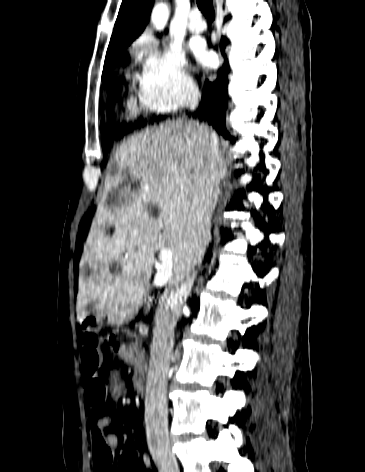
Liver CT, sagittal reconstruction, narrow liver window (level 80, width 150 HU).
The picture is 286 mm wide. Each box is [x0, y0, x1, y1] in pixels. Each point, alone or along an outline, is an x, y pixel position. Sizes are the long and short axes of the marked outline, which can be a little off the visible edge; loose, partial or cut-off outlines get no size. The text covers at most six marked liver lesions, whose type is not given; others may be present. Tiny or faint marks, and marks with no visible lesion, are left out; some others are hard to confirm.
There are at least six marked areas on this plane; they are parts of at least five liver lesions. (1) Hypoattenuating lesion in the left hepatic lobe, 37 x 26 mm overall, outline 112,163 117,163 119,169 122,169 123,166 129,166 136,178 140,181 139,191 133,194 132,201 127,203 126,206 119,206 118,208 108,208 104,203 108,189 115,184 117,180 117,176 110,173. (2) Hypoattenuating lesion, 14 x 12 mm, in the liver, outline 148,202 156,202 158,204 158,206 160,207 159,216 149,216 147,214 146,204. (3) Hypoattenuating lesion, in the left liver lobe, at (115, 268). This plane passes near its edge. (4a) 12 x 10 mm round hypoattenuating part in the left lobe, abutting the liver capsule, outline 81,266 90,266 92,268 92,275 88,277 87,280 84,280 84,278 81,275. (4b) 9 x 7 mm hypoattenuating part in the left hepatic lobe, outline 89,301 94,301 94,311 89,311 89,309 87,308. (5) Hypoattenuating lesion, 8 mm, in the left liver lobe, outline 108,225 111,225 113,227 113,234 106,234 106,227. Lesion 5 is too small to characterize. Lesion 1's attenuation is about 70 HU; the adjacent liver is about 110 HU. It may consist of adjoining lesions.